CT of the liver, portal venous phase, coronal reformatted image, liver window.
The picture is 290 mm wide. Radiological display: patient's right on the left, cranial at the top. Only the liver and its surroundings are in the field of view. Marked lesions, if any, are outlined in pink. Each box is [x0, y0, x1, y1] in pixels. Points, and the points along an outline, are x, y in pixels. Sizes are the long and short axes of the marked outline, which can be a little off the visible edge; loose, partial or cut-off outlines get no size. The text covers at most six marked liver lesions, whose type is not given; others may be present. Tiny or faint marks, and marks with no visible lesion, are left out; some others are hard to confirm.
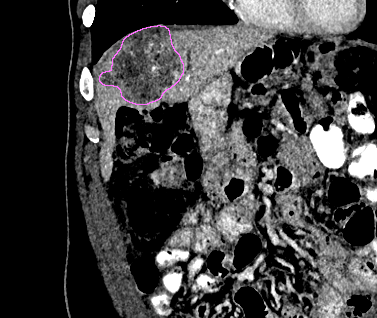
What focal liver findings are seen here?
A hypoattenuating lesion is seen mainly in the right lobe, abutting the liver capsule; it measures about 65 x 50 mm on this plane.
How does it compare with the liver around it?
Its attenuation is about 65 HU; the adjacent liver is about 105 HU. It enhances only in part, measuring from about 35 to 105 HU.